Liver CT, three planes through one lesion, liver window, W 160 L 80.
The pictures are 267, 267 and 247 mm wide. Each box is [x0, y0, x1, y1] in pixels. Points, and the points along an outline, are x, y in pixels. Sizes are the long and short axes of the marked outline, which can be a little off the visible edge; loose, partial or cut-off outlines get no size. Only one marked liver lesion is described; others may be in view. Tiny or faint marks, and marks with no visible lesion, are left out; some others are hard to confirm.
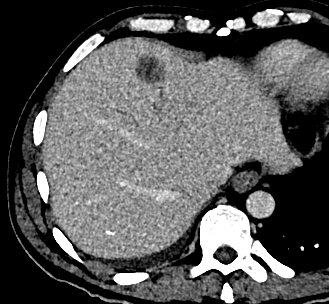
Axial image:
A hypoattenuating lesion is seen in the liver; it measures about 2.6 x 2.1 cm on this slice. It is hypoattenuating to the liver parenchyma by about 45 HU (50 versus 95 HU). It lies within [136, 56, 164, 83].
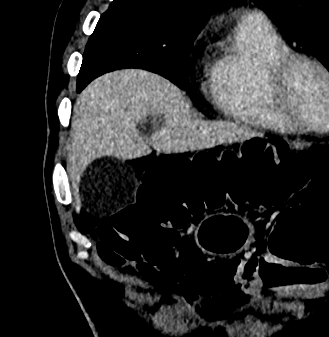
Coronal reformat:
2.6 x 1.8 cm. It lies within [136, 113, 165, 138].
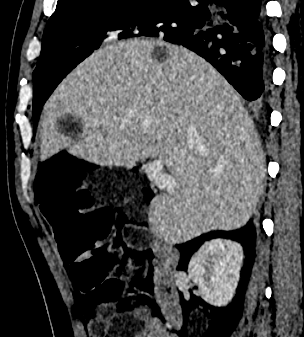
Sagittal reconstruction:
2.3 x 2.0 cm. Location on the image: [56, 113, 82, 138].
Summary: The lesion is 2.4 x 2.3 x 2.1 cm in extent (transverse x anteroposterior x craniocaudal), about 5.6 mL.